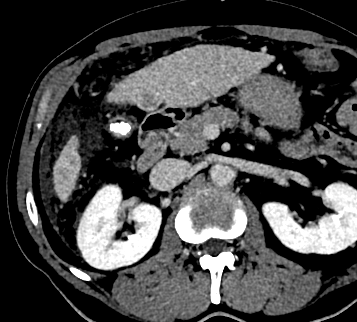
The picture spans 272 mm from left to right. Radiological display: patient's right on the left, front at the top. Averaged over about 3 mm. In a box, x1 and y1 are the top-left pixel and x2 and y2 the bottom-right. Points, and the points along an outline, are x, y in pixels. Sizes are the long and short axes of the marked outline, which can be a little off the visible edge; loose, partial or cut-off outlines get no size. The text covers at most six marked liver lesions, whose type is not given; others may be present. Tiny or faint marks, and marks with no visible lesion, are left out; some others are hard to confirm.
CT of the liver with intravenous contrast, portal venous phase, axial slice, liver window, W 200 L 90.
This slice shows a hypoattenuating lesion in the liver. Location on the image: (147, 98).